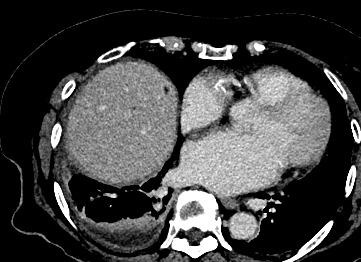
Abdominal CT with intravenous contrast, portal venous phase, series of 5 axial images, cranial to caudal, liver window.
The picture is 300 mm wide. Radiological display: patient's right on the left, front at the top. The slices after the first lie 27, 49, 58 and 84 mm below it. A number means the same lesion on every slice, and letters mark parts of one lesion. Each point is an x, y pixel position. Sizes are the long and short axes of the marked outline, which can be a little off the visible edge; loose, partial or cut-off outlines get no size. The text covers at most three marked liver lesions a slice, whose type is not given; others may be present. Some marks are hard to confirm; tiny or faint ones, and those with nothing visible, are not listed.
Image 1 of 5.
(1) There is a hypoattenuating lesion in the left lobe, measuring about 4 mm. At this size it is too small to characterize. Location on the image: (166, 90).
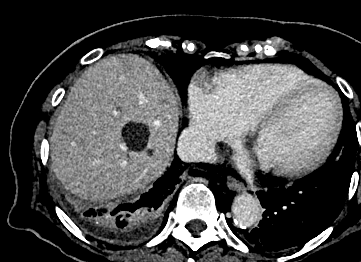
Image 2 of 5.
This slice shows two marked liver lesions. (2) 25 by 22 mm rounded hypoattenuating lesion in the liver, at (135, 135). (3) Hypoattenuating lesion, 4 mm, in the liver, at (150, 152). Lesion 3 is too small to characterize. Lesion 2's attenuation is about 15 HU; the adjacent liver is about 90 HU. It is well circumscribed.
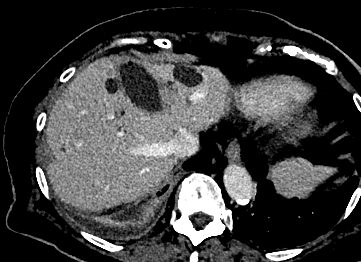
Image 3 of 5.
This slice shows at least three marked areas, which belong to at least two liver lesions. (4a) Oval hypoattenuating part, 50 by 27 mm, in the liver, at (143, 92). (5) Hypoattenuating focal lesion, 25 by 18 mm, in the left lobe, at (186, 74). (4b) 13 by 12 mm round hypoattenuating part in the liver, at (112, 85). Part 4a is hypoattenuating to the liver parenchyma by about 70 HU (15 versus 85 HU). It is well defined.
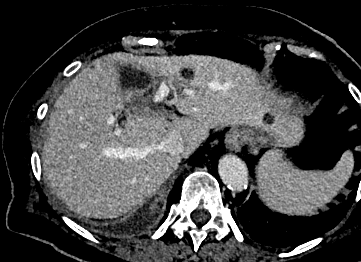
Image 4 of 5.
This slice shows at least three marked liver lesions. (4) 27 by 19 mm hypoattenuating lesion in the liver, at (130, 78). (5) Hypoattenuating focal lesion in the left lobe, at (187, 73). It is larger on the slices above. (6) 7 mm hypoattenuating lesion in the left lobe, at (267, 117). Lesion 6 is too small to characterize. Lesion 4 measures about 15 HU against about 80 HU in the liver around it.
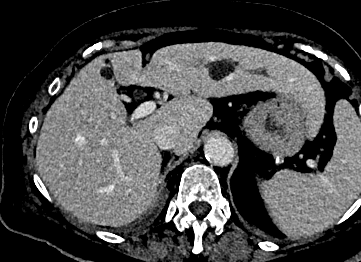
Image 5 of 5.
Three marked liver lesions are seen on this slice. (7) Hypoattenuating focal lesion, 22 by 16 mm, in the left hepatic lobe, at (218, 70). (8) Rounded hypoattenuating focal lesion, 12 by 11 mm, in the liver, at (107, 72). (9) 5 mm hypoattenuating lesion in the liver, at (107, 61). At this size, lesion 9 is too small to characterize. Lesion 7's attenuation is about 10 HU; the adjacent liver is about 95 HU. It is well circumscribed.
Summary: The scan holds more than 15 marked liver lesions. The largest spans 51 mm transverse, 44 mm anteroposterior and 32 mm craniocaudal, volume about 18 mL.